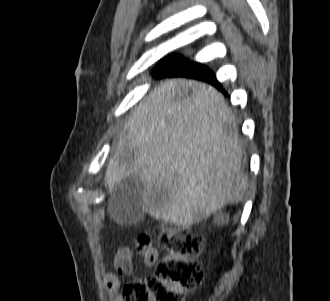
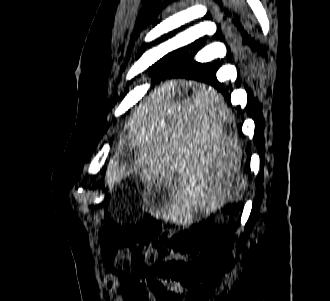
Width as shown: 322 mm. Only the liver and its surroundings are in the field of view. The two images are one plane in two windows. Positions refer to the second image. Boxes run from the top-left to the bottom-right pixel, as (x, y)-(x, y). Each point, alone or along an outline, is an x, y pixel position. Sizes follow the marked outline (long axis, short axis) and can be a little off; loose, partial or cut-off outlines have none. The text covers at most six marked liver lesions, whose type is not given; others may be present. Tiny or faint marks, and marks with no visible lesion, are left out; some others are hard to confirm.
CT of the upper abdomen with intravenous contrast, portal venous phase, sagittal reformat, shown in an abdominal window and a narrow liver window.
This plane shows seven marked areas, which belong to five liver lesions. (1a) Hypoattenuating, poorly enhancing part, 33 x 28 mm, in the right hepatic lobe, within (146, 180)-(170, 210). (2) Lobulated hypoattenuating, poorly enhancing mass lesion, in the right liver lobe, at (128, 153). (3) Poorly enhancing, hypoattenuating focal lesion, 21 x 19 mm, in the right hepatic lobe, within (174, 82)-(193, 101). (4a) Round hypoattenuating part, in the right hepatic lobe, posteriorly, subcapsular, at (230, 127). This plane passes near its edge. (5) Round hypoattenuating, poorly enhancing lesion, 15 x 12 mm, in the right liver lobe, abutting the liver capsule, within (193, 207)-(205, 220). (4b) Hypoattenuating part, in the right liver lobe, posteriorly, at (234, 180). This plane passes near its edge. Part 1a is hypoattenuating to the liver parenchyma by about 40 HU (35 versus 75 HU).